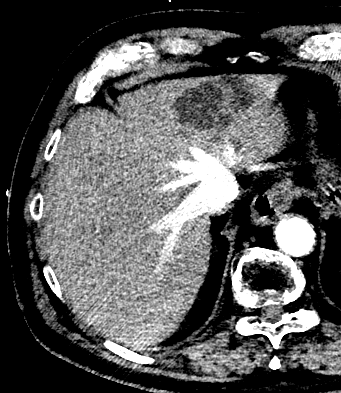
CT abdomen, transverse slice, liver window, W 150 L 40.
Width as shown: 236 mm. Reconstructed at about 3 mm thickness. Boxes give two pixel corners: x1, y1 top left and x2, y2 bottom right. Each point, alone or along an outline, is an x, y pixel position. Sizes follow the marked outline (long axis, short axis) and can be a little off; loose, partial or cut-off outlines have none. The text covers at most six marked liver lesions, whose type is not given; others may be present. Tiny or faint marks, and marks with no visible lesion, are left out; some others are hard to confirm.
FINDINGS: Two marked liver lesions are seen on this slice. (1) Lobulated hypoattenuating lesion in the liver, subcapsular, 5.6 x 3.4 cm overall, outline 233,73 241,75 242,84 251,91 251,98 245,104 238,104 233,100 231,91 222,85 217,85 220,102 228,113 228,122 224,127 190,127 175,116 174,103 184,90 196,87 205,81 212,81 217,85 220,74. (2) Hypoattenuating lesion in the liver, at (236, 144). This slice passes near its lower end. Lesion 1 is hypoattenuating to the liver parenchyma by about 40 HU (10 versus 50 HU). It may consist of adjoining lesions.
Summary: Two liver lesions, the largest 5.6 cm on this slice.